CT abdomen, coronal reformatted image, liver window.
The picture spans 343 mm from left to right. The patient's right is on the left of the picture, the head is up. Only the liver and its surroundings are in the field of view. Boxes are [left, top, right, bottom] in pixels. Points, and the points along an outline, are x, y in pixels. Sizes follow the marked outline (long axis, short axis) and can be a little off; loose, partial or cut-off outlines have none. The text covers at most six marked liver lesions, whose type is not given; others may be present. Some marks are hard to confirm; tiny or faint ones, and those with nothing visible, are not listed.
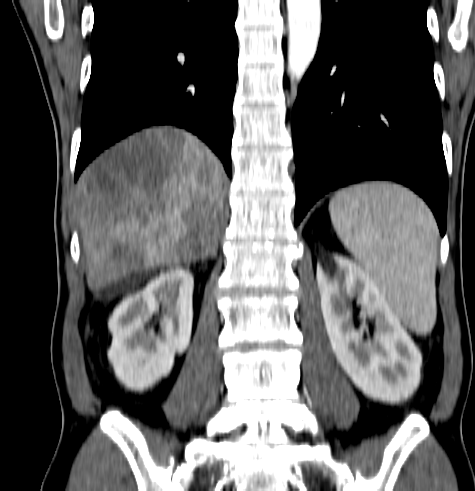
This plane shows four marked areas, which belong to two liver lesions. (1a) Large hypoattenuating part, in the right hepatic lobe, abutting the liver capsule, at (137, 181). (1b) Hypoattenuating part, 4.3 x 3.2 cm, mostly in the right hepatic lobe, within [179, 201, 224, 255]. (2) Lobulated hypoattenuating mass, in the right hepatic lobe, at (128, 256). (1c) 1.3 x 1.0 cm ovoid hypoattenuating part in the liver, within [198, 166, 211, 182]. Part 1a's attenuation is about 50 HU; the adjacent liver is about 75 HU.